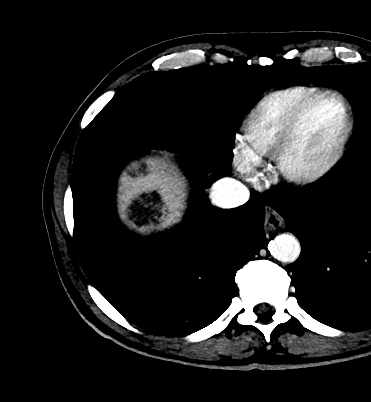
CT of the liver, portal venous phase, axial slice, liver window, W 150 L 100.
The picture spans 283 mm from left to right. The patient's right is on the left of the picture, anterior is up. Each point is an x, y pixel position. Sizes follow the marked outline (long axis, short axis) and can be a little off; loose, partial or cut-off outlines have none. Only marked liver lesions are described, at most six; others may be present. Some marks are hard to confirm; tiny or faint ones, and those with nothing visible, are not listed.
Description: This slice shows two marked liver lesions. (1) Rounded poorly enhancing, hypoattenuating mass lesion, 3.1 x 2.6 cm, in the right lobe, at (147, 209). (2) Ovoid hypoattenuating focal lesion in the right lobe, at (135, 169). This slice passes near its upper end. Lesion 1's attenuation is about 35 HU; the adjacent liver is about 110 HU.
IMPRESSION: Two liver lesions in the right lobe, the largest 3.1 cm on this slice.